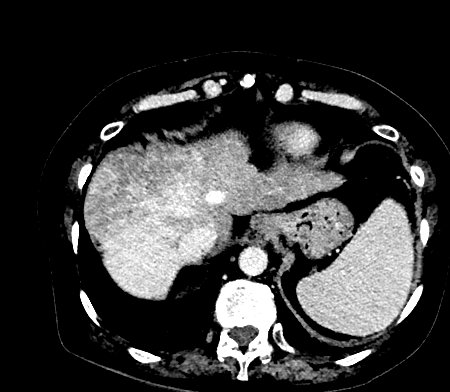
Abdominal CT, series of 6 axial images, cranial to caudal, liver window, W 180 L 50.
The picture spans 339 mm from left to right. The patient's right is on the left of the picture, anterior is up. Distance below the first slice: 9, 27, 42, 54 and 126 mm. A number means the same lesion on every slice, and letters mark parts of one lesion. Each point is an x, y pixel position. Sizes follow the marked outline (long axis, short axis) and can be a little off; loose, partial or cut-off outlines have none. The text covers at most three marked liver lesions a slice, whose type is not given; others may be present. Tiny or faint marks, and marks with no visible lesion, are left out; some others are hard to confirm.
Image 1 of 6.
(1) There is a large lesion mostly in the right hepatic lobe. It lies at (153, 178).
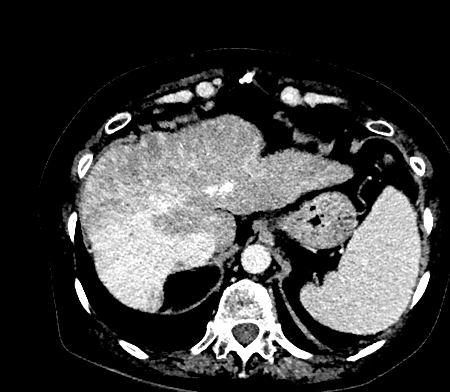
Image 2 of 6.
At least two marked liver lesions are seen on this slice. (2) Lesion, 44 by 24 mm, in the liver, at (181, 220). (1) Large lesion mainly in the right lobe, at (108, 180).
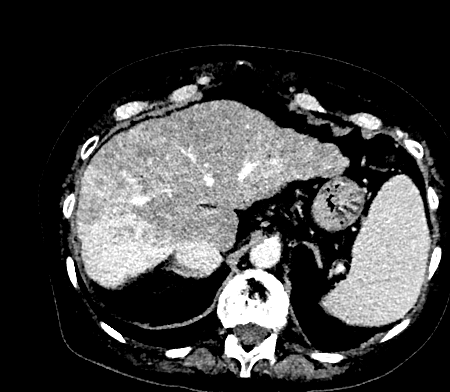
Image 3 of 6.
This slice shows at least two marked liver lesions. (2) Hypoattenuating lesion mainly in the right lobe, at (168, 218). (3) Faintly hypoattenuating focal lesion, in the right lobe, at (93, 213). Lesion 2 measures about 75 HU against about 95 HU in the liver around it.
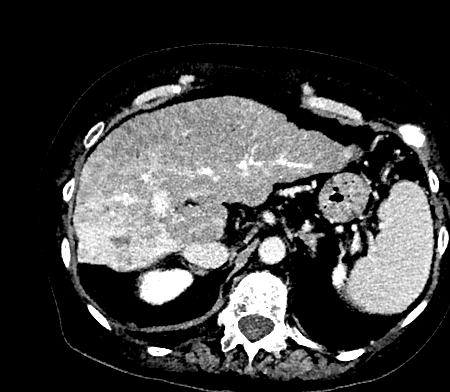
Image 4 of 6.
This slice shows at least two marked areas that join into one lesion outside it. (4a) 14 by 8 mm oval hypoattenuating part in the right lobe, at (117, 241). (4b) Hypoattenuating part, 7 by 5 mm, in the right hepatic lobe, at (128, 260). Part 4a measures about 55 HU against about 100 HU in the liver around it.
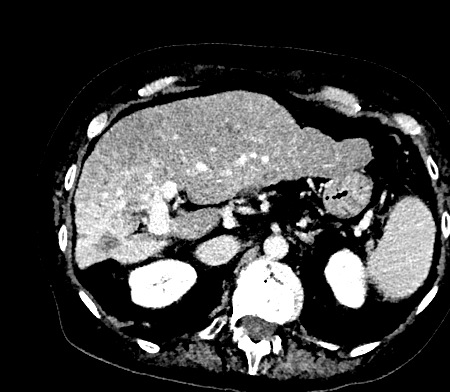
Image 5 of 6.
(4) This slice shows a hypoattenuating lesion in the right hepatic lobe, about 19 by 15 mm. Its attenuation is about 60 HU; the adjacent liver is about 105 HU.
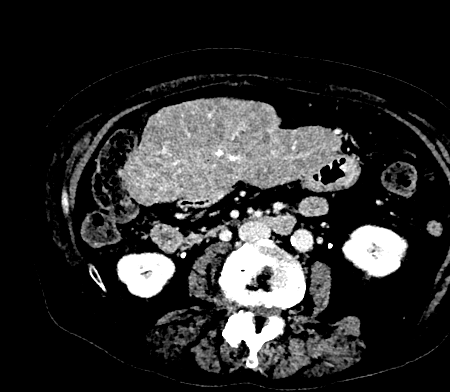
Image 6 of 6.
(5) There is a hypoattenuating lesion in the left lobe. It is hypoattenuating to the liver parenchyma by about 20 HU (55 versus 75 HU). Location on the image: (254, 128).
Summary: Five marked liver lesions are seen on these slices in both lobes.